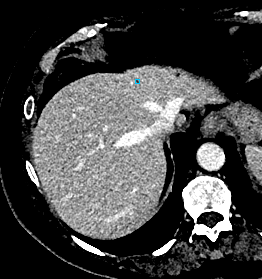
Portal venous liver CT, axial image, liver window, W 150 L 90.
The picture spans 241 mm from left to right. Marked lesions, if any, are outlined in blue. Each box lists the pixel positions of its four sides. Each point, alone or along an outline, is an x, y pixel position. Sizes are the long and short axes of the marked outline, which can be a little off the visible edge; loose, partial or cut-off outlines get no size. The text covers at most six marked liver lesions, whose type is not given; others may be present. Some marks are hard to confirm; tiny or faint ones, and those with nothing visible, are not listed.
This slice shows a hypoattenuating focal lesion in the liver, about 3 mm. It is too small to characterize.